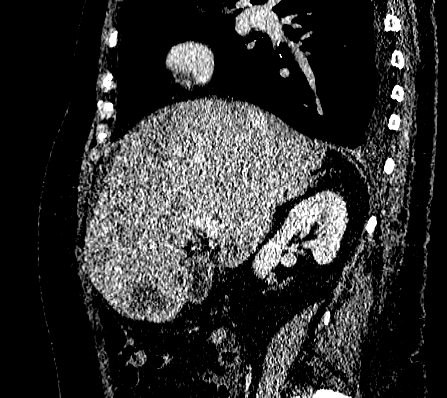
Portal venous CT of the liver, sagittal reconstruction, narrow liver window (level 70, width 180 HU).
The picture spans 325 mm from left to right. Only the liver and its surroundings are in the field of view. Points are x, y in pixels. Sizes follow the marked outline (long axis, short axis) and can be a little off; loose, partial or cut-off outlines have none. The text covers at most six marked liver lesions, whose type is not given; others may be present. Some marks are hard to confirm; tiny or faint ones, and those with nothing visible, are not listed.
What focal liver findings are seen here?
This plane shows five marked liver lesions. (1) Faintly hypoattenuating lesion, mainly in the left lobe, at (121, 227). (2) Hypoattenuating mass lesion in the liver, at (153, 140). (3) Hypoattenuating mass, in the liver, at (164, 300). (4) 1.8 x 1.4 cm poorly enhancing, hypoattenuating focal lesion in the liver, at (234, 249). (5) Hypoattenuating focal lesion in the liver, at (183, 206). This plane passes near its edge.
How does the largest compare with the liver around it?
Lesion 1 measures about 70 HU against about 85 HU in the liver around it.